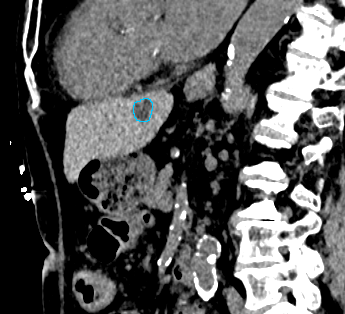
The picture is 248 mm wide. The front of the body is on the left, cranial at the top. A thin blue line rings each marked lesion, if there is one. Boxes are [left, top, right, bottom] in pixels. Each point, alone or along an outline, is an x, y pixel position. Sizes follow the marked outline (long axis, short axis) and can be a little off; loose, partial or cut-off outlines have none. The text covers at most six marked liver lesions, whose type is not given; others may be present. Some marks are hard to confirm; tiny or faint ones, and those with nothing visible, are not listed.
Liver CT, sagittal reformat, liver window.
On this image: A hypoattenuating focal lesion is seen in the left liver lobe; it measures about 1.6 x 1.3 cm on this plane. Its attenuation is about 10 HU; the adjacent liver is about 60 HU.
IMPRESSION: Hypoattenuating focal lesion in the left liver lobe, up to 1.6 cm here.